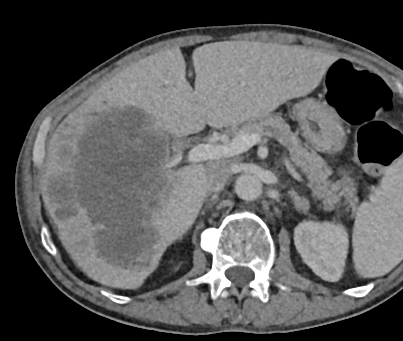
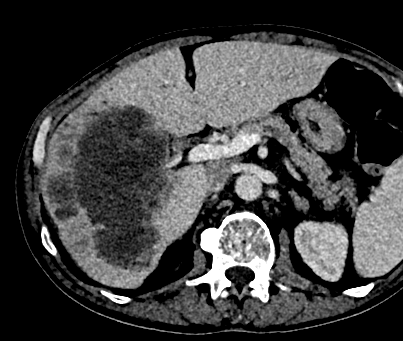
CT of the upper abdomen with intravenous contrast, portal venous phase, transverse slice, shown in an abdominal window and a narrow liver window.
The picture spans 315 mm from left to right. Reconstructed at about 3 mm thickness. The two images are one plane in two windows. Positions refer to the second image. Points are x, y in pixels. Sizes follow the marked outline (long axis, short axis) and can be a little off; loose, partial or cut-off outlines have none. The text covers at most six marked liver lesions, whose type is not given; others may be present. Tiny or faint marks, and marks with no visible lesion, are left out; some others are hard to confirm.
{"findings": "A large hypoattenuating, poorly enhancing lesion is seen mostly in the right hepatic lobe.", "appearance": "It measures about 35 HU against about 85 HU in the liver around it. Its outline is notched, as when neighboring lesions touch.", "position": "(116, 174).", "impression": "Large hypoattenuating, poorly enhancing lesion mostly in the right hepatic lobe."}